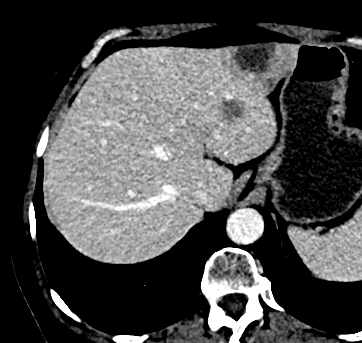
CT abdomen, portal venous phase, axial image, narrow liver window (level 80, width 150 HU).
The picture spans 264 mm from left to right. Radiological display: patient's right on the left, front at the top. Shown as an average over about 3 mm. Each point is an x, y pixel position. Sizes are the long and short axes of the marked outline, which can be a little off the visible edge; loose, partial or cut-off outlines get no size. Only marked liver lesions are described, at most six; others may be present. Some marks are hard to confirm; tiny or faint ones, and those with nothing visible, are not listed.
Description: Two focal liver lesions are marked on this slice. (1) Hypoattenuating mass lesion, in the left hepatic lobe, abutting the liver capsule, at (260, 63). (2) 19 by 17 mm round hypoattenuating lesion in the left hepatic lobe, at (230, 110). Lesion 1 measures about 50 HU against about 95 HU in the liver around it. It is partially enhancing, ranging from about 25 to 90 HU.
Conclusion: Multiple liver lesions in the left lobe.